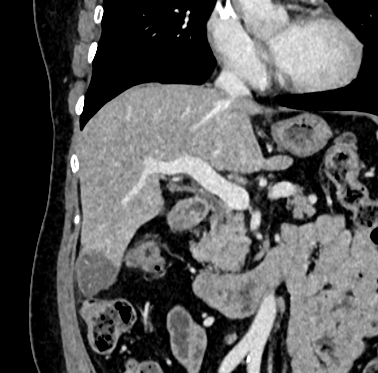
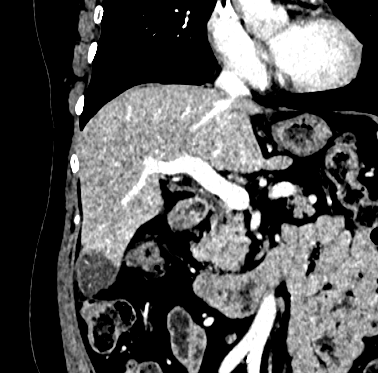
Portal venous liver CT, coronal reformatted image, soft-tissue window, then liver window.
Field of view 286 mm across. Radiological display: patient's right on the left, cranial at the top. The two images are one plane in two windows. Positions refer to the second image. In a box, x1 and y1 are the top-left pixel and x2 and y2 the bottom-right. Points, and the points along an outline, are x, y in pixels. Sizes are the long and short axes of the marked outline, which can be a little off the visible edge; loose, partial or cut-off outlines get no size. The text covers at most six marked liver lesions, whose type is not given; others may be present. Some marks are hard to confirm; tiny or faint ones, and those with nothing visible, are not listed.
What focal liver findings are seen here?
This plane shows a rounded hypoattenuating, poorly enhancing mass lesion in the right liver lobe, about 3.4 x 2.9 cm.
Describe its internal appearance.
Its attenuation is about 35 HU; the adjacent liver is about 100 HU.
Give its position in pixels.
Its bounding box is x1=77 y1=253 x2=115 y2=293.